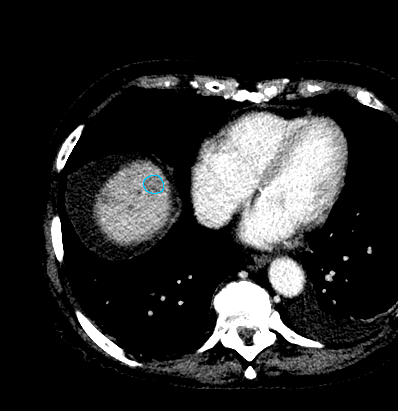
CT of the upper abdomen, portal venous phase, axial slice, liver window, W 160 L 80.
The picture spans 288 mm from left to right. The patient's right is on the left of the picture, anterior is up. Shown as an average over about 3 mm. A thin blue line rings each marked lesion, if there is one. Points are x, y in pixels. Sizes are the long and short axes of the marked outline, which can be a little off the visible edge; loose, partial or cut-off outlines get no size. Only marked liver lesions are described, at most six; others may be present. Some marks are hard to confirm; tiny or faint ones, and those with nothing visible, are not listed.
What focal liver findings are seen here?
There is a hypoattenuating focal lesion in the liver, measuring about 14 x 13 mm.
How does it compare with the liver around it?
It measures about 80 HU against about 100 HU in the liver around it.